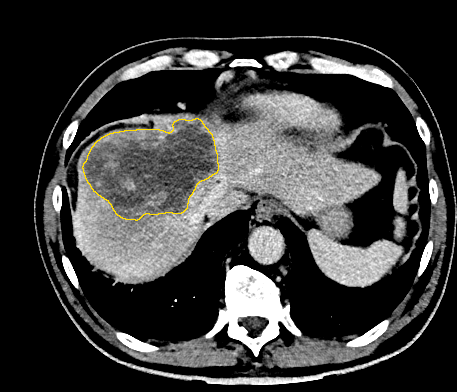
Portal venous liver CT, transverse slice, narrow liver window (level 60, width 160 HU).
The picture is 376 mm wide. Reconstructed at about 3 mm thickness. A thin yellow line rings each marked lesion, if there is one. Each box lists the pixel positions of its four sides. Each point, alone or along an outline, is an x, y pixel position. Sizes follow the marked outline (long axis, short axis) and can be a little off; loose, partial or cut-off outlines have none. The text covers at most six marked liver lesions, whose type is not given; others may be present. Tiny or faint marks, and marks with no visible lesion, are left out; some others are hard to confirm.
- Findings: There is a hypoattenuating, poorly enhancing lesion mostly in the right hepatic lobe, measuring about 110 by 75 mm.
- Appearance: It is hypoattenuating to the liver parenchyma by about 40 HU (40 versus 80 HU).
- Impression: Hypoattenuating, poorly enhancing lesion, 11.0 cm, mostly in the right hepatic lobe.